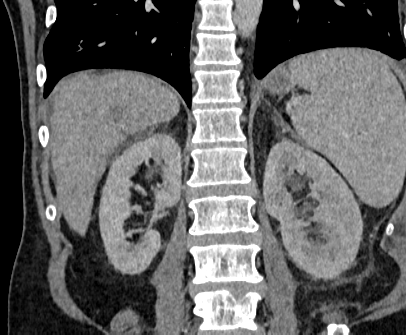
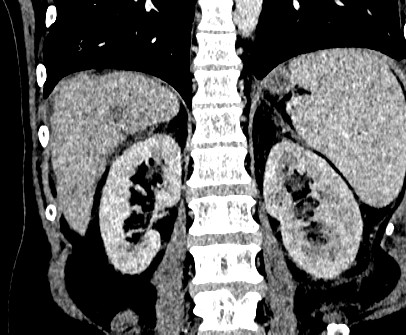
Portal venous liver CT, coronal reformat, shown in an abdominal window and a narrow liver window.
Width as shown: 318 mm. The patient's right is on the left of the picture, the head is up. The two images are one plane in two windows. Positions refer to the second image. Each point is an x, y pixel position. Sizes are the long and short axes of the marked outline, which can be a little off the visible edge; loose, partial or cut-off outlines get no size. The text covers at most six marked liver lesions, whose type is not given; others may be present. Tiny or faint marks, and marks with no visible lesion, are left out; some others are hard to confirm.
Hypoattenuating focal lesion in the right liver lobe. It is hypoattenuating to the liver parenchyma by about 20 HU (45 versus 65 HU). Position: (120, 114).